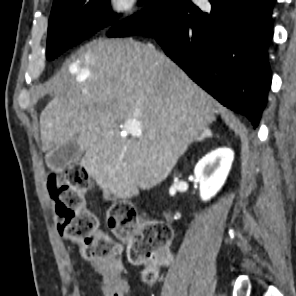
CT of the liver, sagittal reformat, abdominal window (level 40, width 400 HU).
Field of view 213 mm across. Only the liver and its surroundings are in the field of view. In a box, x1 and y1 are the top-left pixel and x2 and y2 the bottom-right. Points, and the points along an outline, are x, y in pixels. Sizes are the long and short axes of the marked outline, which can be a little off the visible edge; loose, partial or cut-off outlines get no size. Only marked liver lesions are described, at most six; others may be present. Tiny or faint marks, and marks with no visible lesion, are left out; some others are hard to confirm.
FINDINGS: This plane shows two marked liver lesions. (1) Hyperattenuating lesion, 16 by 12 mm, in the liver, outline 73,61 79,61 79,68 87,69 89,71 89,76 87,76 84,80 77,80 76,74 69,74 71,63. (2) Hyperattenuating lesion in the liver, at (82, 91). Lesion 1's attenuation is about 205 HU; the adjacent liver is about 70 HU.
IMPRESSION: Multiple liver lesions, up to 1.6 cm here.